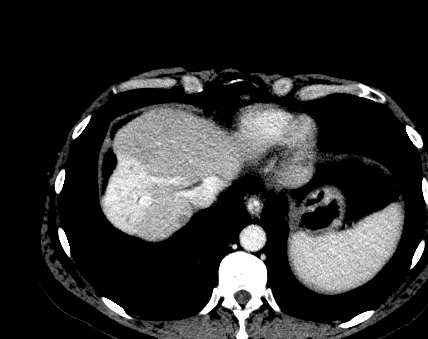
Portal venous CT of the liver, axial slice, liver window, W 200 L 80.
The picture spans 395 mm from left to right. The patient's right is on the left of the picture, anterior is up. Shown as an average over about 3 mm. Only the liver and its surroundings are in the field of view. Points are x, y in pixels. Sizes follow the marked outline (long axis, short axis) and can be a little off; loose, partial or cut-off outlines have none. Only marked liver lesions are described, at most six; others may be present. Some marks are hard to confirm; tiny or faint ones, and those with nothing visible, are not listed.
This slice shows a hypoattenuating lesion in the right lobe, toward the back, abutting the liver capsule. This slice passes near its upper end. Location on the image: (183, 220).